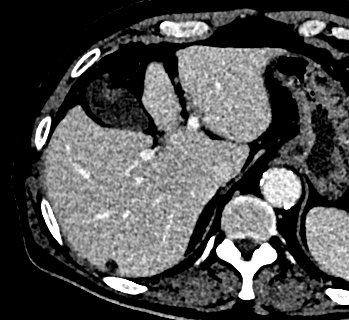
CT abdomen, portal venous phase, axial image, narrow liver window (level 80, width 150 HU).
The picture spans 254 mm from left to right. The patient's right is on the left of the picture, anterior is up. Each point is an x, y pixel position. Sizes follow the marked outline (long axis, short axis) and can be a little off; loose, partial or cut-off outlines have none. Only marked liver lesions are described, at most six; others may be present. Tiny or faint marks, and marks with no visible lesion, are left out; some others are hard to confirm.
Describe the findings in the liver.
This slice shows a round hypoattenuating lesion in the right lobe, toward the back, about 10 by 9 mm.
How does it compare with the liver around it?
It measures about 10 HU against about 100 HU in the liver around it. It is well defined.
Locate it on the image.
It lies at (111, 266).